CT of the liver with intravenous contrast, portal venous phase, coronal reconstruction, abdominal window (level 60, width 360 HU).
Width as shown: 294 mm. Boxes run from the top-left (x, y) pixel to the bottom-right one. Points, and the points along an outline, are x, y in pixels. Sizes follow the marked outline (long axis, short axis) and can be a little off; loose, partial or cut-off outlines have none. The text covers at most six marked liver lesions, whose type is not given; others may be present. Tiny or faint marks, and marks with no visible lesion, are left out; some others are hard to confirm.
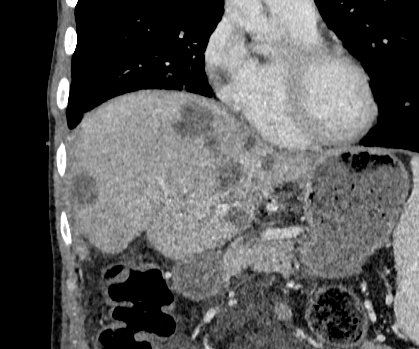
- Findings: There are five marked areas on this plane; they are parts of four liver lesions. (1a) Hypoattenuating part in the liver, 68 x 30 mm overall, outline 189,101 198,101 211,108 216,116 212,133 218,140 221,152 227,158 232,158 241,164 242,173 239,179 222,192 219,192 215,186 217,163 203,141 199,137 192,139 177,133 176,124 181,107. (2) Rounded hypoattenuating, poorly enhancing lesion, 25 x 23 mm, in the right lobe, outline 75,174 87,174 94,178 97,190 97,197 95,202 86,204 85,206 76,206 71,202 69,199 68,183 70,178. (3) 16 x 15 mm rounded hypoattenuating lesion in the liver, outline 232,207 240,207 245,211 248,219 244,226 236,227 226,219 226,215. (1b) Poorly enhancing, hypoattenuating part in the liver, at (249, 140). (4) Hypoattenuating focal lesion, 13 x 10 mm, in the left hepatic lobe, outline 266,154 272,154 275,157 275,163 273,169 271,170 262,169 262,158.
- Appearance: Part 1a is hypoattenuating to the liver parenchyma by about 55 HU (40 versus 95 HU). It is partially enhancing, ranging from about 10 to 75 HU. It may consist of adjoining lesions. It is well defined.
- Impression: Multiple liver lesions in both lobes, up to 6.8 cm here. All are hypoattenuating to the liver.